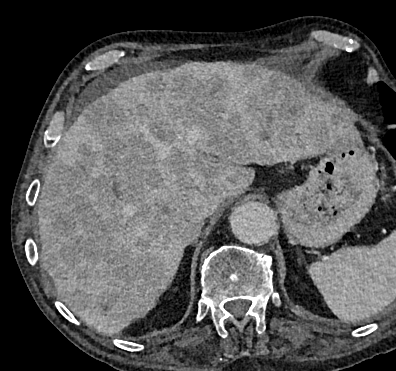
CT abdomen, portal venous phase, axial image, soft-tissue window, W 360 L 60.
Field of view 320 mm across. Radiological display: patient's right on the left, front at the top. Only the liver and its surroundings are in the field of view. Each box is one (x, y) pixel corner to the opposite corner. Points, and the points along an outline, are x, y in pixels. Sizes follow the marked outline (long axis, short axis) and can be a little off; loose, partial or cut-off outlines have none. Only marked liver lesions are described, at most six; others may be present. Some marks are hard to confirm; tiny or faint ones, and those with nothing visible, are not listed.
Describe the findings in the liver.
This slice shows at least four marked areas, which belong to at least two liver lesions. (1a) Large hypoattenuating part mostly in the right hepatic lobe, at (88, 255). (1b) Large hypoattenuating part in the liver, at (220, 167). (1c) Hypoattenuating part in the left lobe, 8.9 x 5.6 cm overall, outline 250,64 259,65 265,75 279,72 303,84 301,118 326,126 327,138 322,144 309,142 303,147 295,144 285,147 275,133 263,141 249,128 253,117 247,100 259,92 262,82 244,76 244,68. (2) Hypoattenuating lesion, 0.5 cm, in the left hepatic lobe, within (334, 116) to (339, 121). Lesion 2 is too small to characterize.
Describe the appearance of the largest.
Part 1a measures about 70 HU against about 90 HU in the liver around it. It could be a cluster of lesions or two adjacent lesions that have merged.